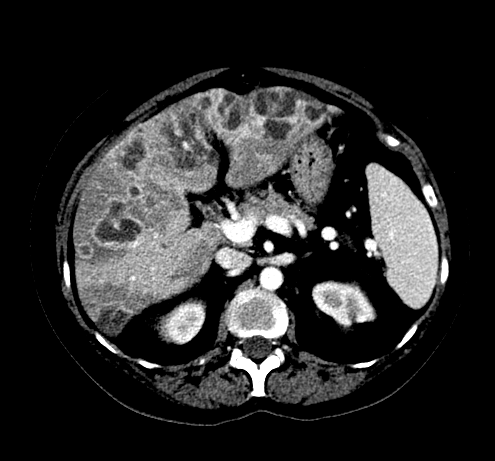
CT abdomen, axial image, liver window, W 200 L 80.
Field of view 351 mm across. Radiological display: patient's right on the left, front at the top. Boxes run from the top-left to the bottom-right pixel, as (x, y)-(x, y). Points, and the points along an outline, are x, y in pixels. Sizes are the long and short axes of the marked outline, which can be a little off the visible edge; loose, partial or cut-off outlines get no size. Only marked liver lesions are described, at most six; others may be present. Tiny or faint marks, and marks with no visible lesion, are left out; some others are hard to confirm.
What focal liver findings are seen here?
There are at least seven marked areas on this slice; they are parts of at least two liver lesions. (1a) Large hypoattenuating part mainly in the left lobe, at (187, 132). (2a) Hypoattenuating part in the right hepatic lobe, at (122, 222). (1b) Hypoattenuating part mainly in the right lobe, at (129, 156). (2b) Round hypoattenuating part, 23 by 21 mm, in the right liver lobe, toward the back, within (96, 306)-(128, 334). (2c) Hypoattenuating part in the right hepatic lobe, posteriorly, at (119, 293). (2d) Hypoattenuating part in the right liver lobe, at (96, 255).
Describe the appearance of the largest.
Part 1a is hypoattenuating to the liver parenchyma by about 35 HU (60 versus 95 HU). Its attenuation is heterogeneous, from about 20 to 115 HU. It may consist of adjoining lesions.